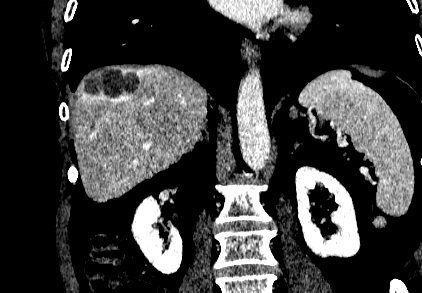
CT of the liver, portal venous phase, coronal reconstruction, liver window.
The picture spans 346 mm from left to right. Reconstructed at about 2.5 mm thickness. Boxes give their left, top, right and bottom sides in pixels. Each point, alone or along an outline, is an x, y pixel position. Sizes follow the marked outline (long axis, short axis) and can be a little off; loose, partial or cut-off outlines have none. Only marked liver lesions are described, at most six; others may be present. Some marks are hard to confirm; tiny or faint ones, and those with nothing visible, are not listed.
Poorly enhancing, hypoattenuating lesion in the liver, about 46 by 25 mm. It is hypoattenuating to the liver parenchyma by about 55 HU (55 versus 110 HU). It is well defined. Its bounding box is left=84, top=68, right=138, bottom=97.